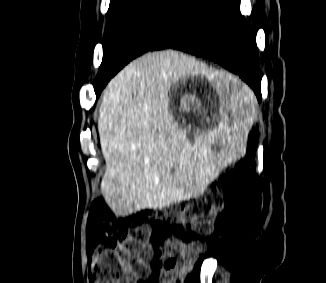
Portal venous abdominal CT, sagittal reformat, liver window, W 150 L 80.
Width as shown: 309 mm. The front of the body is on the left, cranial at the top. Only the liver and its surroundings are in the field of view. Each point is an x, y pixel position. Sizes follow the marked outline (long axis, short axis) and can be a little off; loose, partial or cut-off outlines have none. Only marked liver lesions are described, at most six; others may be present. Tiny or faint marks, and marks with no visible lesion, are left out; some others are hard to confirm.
Description: One marked liver lesion appears as two separate parts on this plane. (1a) Large lobulated hypoattenuating part, in the right hepatic lobe, at (195, 102). (1b) 1.0 x 0.8 cm round hypoattenuating part in the right liver lobe, toward the back, at (216, 147). Part 1a is hypoattenuating to the liver parenchyma by about 50 HU (55 versus 105 HU). It is partially enhancing, ranging from about 30 to 90 HU. Its outline is notched, as when neighboring lesions touch.